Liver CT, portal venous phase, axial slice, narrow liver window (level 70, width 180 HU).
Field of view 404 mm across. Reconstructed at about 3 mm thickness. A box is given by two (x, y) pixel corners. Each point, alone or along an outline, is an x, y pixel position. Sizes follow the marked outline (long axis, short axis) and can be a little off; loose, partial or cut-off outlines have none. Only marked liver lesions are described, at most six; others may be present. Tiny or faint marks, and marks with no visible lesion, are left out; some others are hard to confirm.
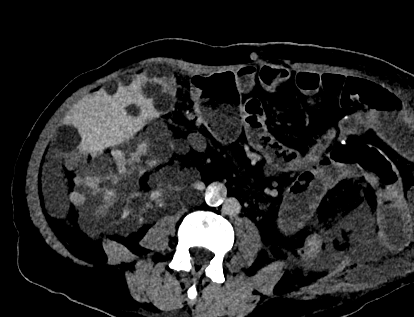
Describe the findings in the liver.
There are five marked areas on this slice; they are parts of three liver lesions. (1) 30 x 28 mm round hypoattenuating lesion in the right lobe, within (52, 124)-(80, 152). (2a) Oval hypoattenuating part in the liver, at (161, 96). It is larger on the slices above. (2b) Lobulated hypoattenuating part, in the liver, at (111, 86). This slice passes near its lower end. (2c) Hypoattenuating part, mostly in the left hepatic lobe, at (148, 72). This slice passes near its lower end. (3) 16 x 13 mm hypoattenuating focal lesion in the liver, within (125, 104)-(140, 116).
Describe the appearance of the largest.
Lesion 1's attenuation is about 5 HU; the adjacent liver is about 80 HU.